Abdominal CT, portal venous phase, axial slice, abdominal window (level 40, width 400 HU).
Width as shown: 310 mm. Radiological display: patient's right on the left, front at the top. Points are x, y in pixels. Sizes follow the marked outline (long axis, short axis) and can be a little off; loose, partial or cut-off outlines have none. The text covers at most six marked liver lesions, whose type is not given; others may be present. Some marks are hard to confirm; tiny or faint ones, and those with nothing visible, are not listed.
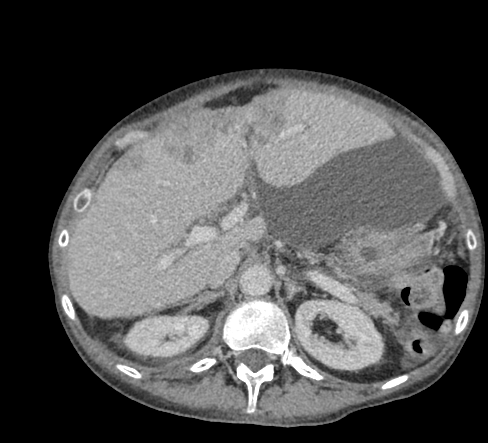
This slice shows two marked liver lesions. (1) Large hypoattenuating mass lesion, mainly in the left lobe, at (190, 131). (2) Ovoid hypoattenuating focal lesion, 1.7 x 1.2 cm, in the liver, at (133, 162). Lesion 1's attenuation is about 80 HU; the adjacent liver is about 105 HU. It may consist of adjoining lesions.